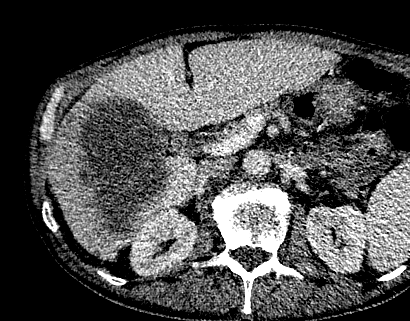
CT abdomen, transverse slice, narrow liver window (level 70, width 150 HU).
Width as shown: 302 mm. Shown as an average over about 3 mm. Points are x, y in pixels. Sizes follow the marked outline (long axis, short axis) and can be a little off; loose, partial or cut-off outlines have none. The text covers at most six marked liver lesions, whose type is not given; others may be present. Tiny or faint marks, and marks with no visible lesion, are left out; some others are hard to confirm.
There is an ovoid hypoattenuating mass lesion in the right hepatic lobe, measuring about 104 x 69 mm. It measures about 35 HU against about 80 HU in the liver around it.